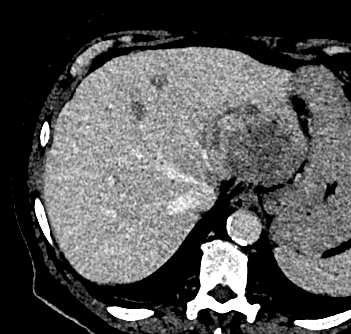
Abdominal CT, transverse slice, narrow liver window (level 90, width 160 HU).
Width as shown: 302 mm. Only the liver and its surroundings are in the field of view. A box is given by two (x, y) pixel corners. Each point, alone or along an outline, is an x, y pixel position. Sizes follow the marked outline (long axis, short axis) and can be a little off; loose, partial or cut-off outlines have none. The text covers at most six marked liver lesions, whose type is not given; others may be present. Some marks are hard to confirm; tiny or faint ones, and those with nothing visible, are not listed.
This slice shows at least three marked liver lesions. (1) Large hypoattenuating lesion in the left lobe, at (251, 143). (2) 17 by 13 mm hypoattenuating focal lesion in the liver, within (130, 101)-(145, 119). (3) Round hypoattenuating lesion, 14 by 12 mm, in the left hepatic lobe, within (151, 75)-(167, 88). Lesion 1 is hypoattenuating to the liver parenchyma by about 30 HU (70 versus 100 HU).